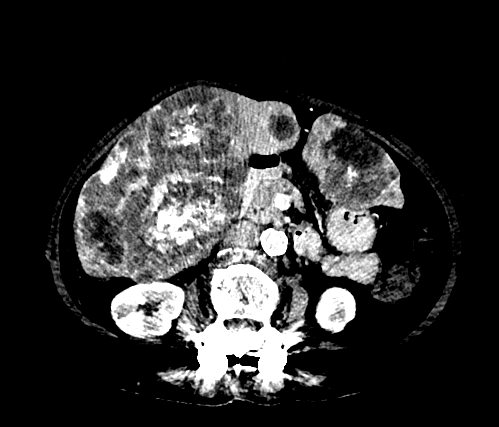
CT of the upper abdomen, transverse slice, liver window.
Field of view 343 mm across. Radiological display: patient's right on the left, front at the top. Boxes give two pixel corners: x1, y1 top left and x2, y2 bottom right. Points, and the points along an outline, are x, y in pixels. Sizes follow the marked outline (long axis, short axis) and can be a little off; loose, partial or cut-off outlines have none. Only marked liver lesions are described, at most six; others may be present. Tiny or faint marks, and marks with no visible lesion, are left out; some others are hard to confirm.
- Findings: One marked liver lesion appears as three separate parts on this slice. (1a) 144 x 101 mm heterogeneous part in the liver, within x1=81 y1=81 x2=244 y2=282. (1b) 58 x 50 mm hypoattenuating part mainly in the left lobe, abutting the liver capsule, within x1=322 y1=126 x2=397 y2=206. (1c) 21 x 18 mm round hypoattenuating part in the left hepatic lobe, within x1=269 y1=113 x2=296 y2=141.